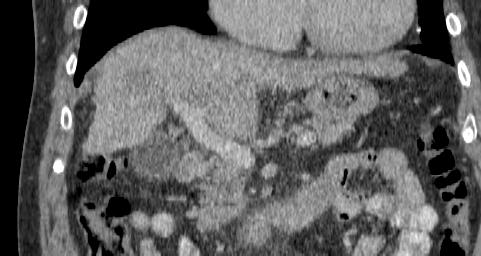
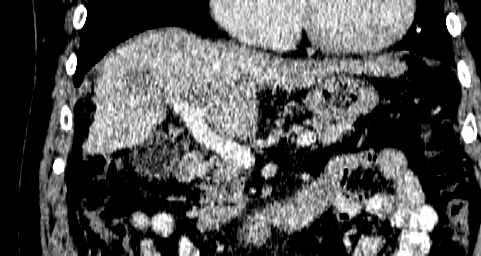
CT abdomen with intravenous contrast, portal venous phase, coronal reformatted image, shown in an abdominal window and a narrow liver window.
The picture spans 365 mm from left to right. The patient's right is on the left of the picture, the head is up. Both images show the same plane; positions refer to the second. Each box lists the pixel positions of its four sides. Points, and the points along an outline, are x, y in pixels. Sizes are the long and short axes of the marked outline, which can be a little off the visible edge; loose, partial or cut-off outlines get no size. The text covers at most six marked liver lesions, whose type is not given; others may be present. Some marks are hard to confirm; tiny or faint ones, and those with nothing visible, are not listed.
- Findings: Rounded hypoattenuating focal lesion in the right liver lobe, about 2.2 x 2.0 cm.
- Appearance: Its attenuation is about 50 HU; the adjacent liver is about 80 HU.
- Position: left=125, top=66, right=152, bottom=91.
- Impression: Rounded hypoattenuating focal lesion, 2.2 cm, in the right liver lobe.